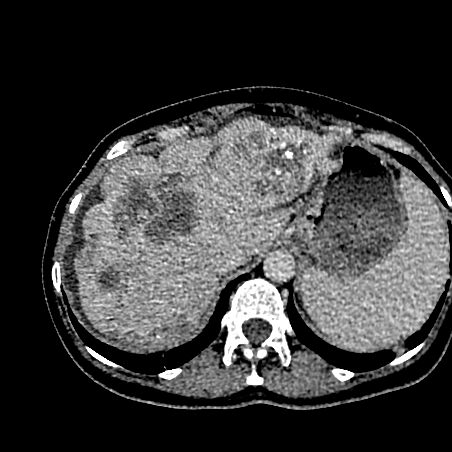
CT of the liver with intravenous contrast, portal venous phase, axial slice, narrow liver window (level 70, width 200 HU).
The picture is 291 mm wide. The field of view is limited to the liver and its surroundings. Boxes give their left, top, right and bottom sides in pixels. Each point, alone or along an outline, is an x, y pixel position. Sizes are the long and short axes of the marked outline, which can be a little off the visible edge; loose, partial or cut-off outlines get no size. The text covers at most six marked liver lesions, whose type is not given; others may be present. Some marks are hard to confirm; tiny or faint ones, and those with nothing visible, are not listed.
Description: This slice shows at least three marked areas, which belong to at least two liver lesions. (1a) 6.2 x 5.4 cm hypoattenuating part mostly in the right hepatic lobe, outline (164, 161) (174, 161) (178, 163) (187, 177) (187, 187) (194, 194) (196, 199) (195, 207) (198, 220) (194, 228) (189, 234) (161, 245) (154, 244) (141, 236) (130, 241) (119, 239) (116, 236) (113, 227) (112, 209) (118, 199) (124, 182) (132, 177) (153, 177) (159, 172). (2) Lobulated hypoattenuating lesion, mainly in the left lobe, at (282, 176). (1b) 1.8 x 1.7 cm round hypoattenuating, poorly enhancing part in the right liver lobe, outline (103, 267) (112, 267) (120, 274) (120, 281) (117, 287) (108, 293) (100, 291) (95, 283) (95, 273). Part 1a's attenuation is about 55 HU; the adjacent liver is about 95 HU. It is partially enhancing, ranging from about 25 to 95 HU.
Summary: Multiple liver lesions in both lobes. All are hypoattenuating to the liver.